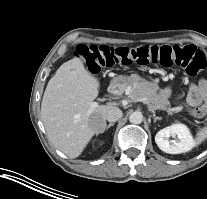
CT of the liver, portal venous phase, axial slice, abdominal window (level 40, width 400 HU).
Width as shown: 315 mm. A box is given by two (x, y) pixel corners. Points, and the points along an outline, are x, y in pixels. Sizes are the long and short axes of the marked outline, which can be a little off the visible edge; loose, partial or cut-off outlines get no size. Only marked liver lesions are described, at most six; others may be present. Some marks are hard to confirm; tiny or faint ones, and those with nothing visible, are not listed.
Description: Two marked liver lesions are seen on this slice. (1) Hypoattenuating mass, 32 x 27 mm, in the right hepatic lobe, outline (93, 112) (97, 112) (98, 113) (100, 113) (104, 120) (104, 128) (103, 130) (101, 131) (95, 131) (91, 129) (88, 126) (88, 118) (90, 114). (2) 4 mm hypoattenuating lesion in the right lobe, toward the front, outline (70, 69) (71, 69) (72, 69) (71, 70). At this size, lesion 2 is too small to characterize. Lesion 1's attenuation is about 75 HU; the adjacent liver is about 110 HU.
IMPRESSION: Multiple liver lesions in the right lobe, up to 3.2 cm here.